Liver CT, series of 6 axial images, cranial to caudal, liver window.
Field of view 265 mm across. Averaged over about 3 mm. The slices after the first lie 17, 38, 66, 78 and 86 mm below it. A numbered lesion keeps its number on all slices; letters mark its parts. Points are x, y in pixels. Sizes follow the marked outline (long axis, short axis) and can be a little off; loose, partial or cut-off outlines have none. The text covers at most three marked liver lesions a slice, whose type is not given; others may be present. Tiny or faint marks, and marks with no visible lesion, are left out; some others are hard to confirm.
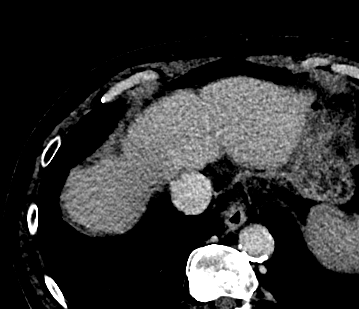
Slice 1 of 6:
No focal liver lesion is marked on this slice.
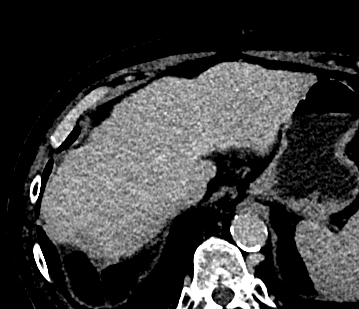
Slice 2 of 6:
(1) This slice shows an oval hypoattenuating lesion in the right liver lobe, toward the back, about 11 x 7 mm. Its attenuation is about 65 HU; the adjacent liver is about 85 HU. It lies at (84, 238).
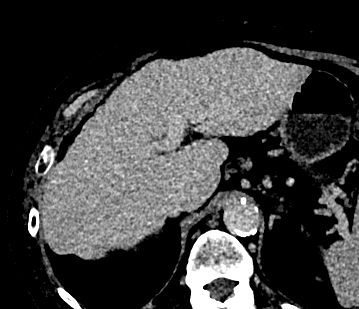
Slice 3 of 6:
No marked lesion here.
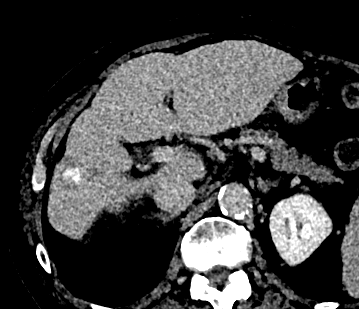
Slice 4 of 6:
(2) This slice shows a hyperattenuating focal lesion in the right hepatic lobe. It is larger on the slices below. It is hyperattenuating to the liver parenchyma by about 45 HU (140 versus 95 HU). Location on the image: (74, 175).
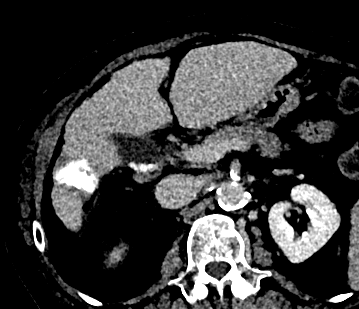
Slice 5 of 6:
(2) An oval hyperattenuating mass is seen in the right liver lobe, subcapsular; it measures about 34 x 25 mm on this slice. Its attenuation is heterogeneous. It contains markedly hyperattenuating material (over 500 HU).
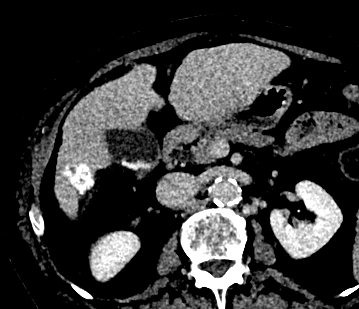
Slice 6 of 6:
(2) This slice shows a hyperattenuating lesion in the right lobe, about 24 x 20 mm. Its attenuation is about 165 HU; the adjacent liver is about 95 HU. Its attenuation is heterogeneous.
Summary: The scan holds two marked liver lesions in the right lobe.